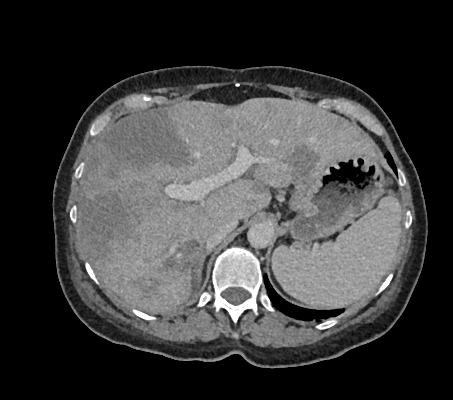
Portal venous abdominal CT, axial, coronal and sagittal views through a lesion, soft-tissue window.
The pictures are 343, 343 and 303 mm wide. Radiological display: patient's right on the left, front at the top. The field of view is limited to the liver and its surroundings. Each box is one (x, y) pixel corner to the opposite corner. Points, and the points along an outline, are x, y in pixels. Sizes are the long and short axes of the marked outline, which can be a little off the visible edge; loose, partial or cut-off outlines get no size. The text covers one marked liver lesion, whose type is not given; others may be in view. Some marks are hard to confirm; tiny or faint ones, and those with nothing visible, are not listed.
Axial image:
A hypoattenuating lesion is seen in the right hepatic lobe, toward the back. Its attenuation is about 55 HU; the adjacent liver is about 80 HU. It lies at (149, 287).
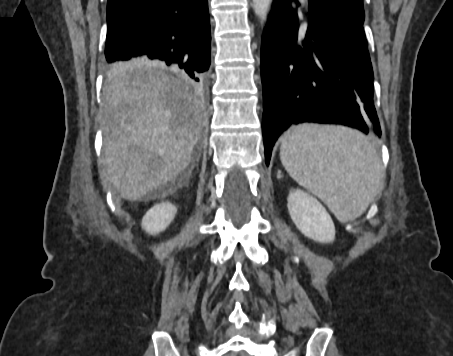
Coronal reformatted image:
Location on the image: (152, 162).
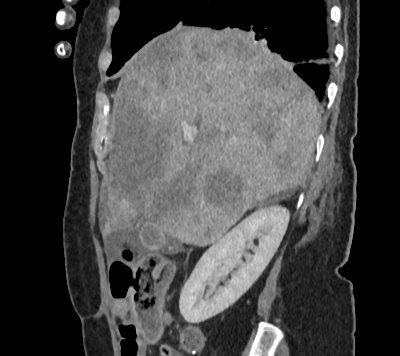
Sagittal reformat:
Location on the image: (286, 161).
IMPRESSION: Hypoattenuating lesion in the right hepatic lobe.